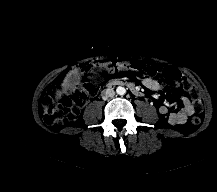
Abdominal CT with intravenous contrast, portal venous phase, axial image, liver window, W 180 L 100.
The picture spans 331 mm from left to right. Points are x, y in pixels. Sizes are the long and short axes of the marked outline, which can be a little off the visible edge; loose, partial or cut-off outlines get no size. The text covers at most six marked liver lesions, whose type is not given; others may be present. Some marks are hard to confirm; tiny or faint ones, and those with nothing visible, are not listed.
Description: A mildly hypoattenuating lesion is seen in the right hepatic lobe. This slice passes near its lower end. Its attenuation is about 65 HU; the adjacent liver is about 80 HU. Location on the image: (73, 79).
Summary: Mildly hypoattenuating lesion in the right hepatic lobe on this slice.